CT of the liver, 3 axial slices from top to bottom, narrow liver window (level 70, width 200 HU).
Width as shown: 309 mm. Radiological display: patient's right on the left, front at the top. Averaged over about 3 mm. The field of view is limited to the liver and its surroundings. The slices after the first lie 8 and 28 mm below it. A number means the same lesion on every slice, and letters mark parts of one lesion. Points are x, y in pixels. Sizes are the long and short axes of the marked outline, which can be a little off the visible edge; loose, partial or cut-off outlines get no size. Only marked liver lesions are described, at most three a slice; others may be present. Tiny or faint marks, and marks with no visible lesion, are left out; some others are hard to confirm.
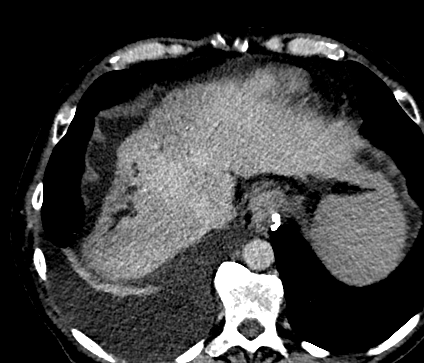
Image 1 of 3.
(1) Hypoattenuating mass lesion in the right lobe. It is hypoattenuating to the liver parenchyma by about 25 HU (60 versus 85 HU). Its attenuation is heterogeneous, from about 5 to 95 HU. Location on the image: (131, 186).
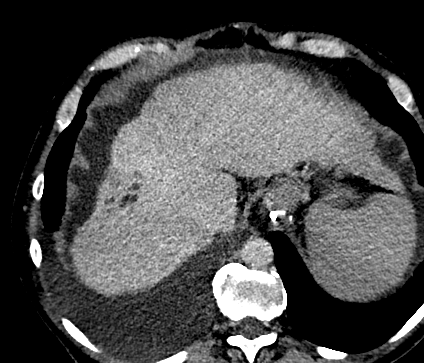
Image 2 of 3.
(1) Oval faintly hypoattenuating lesion in the right liver lobe, about 3.7 x 2.8 cm. It measures about 80 HU against about 95 HU in the liver around it. It is heterogeneous, ranging from about 25 to 100 HU.
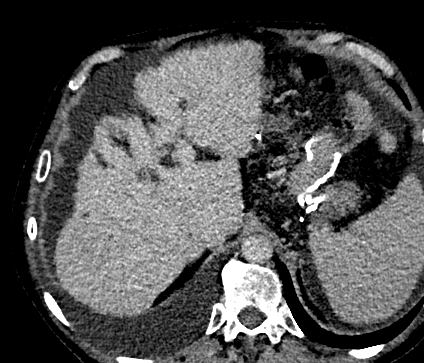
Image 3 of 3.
(2) This slice shows a hypoattenuating lesion in the liver, about 0.8 x 0.6 cm. It is too small to characterize. Location on the image: (182, 104).
Summary: Two liver lesions are marked in the scan.